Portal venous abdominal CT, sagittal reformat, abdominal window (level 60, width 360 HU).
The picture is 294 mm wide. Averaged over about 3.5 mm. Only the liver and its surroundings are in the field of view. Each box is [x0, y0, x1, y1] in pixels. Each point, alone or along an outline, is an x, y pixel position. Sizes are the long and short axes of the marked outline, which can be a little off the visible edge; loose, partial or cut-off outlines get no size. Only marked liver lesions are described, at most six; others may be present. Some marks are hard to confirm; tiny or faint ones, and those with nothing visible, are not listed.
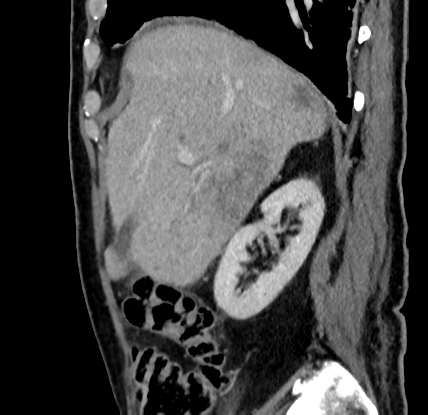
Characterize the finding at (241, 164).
Large hypoattenuating mass lesion in the right lobe, subcapsular. It measures about 65 HU against about 90 HU in the liver around it.
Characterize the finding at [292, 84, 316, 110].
Rounded hypoattenuating, poorly enhancing lesion in the right liver lobe, toward the back, about 19 x 16 mm. It is hypoattenuating to the liver parenchyma by about 45 HU (40 versus 85 HU).